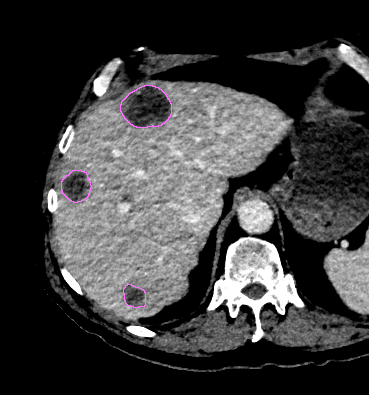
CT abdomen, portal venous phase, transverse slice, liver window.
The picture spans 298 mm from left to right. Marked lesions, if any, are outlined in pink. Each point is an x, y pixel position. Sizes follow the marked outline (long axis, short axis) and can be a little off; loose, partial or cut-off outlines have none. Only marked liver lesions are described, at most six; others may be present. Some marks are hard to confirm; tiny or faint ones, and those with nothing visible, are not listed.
Findings: This slice shows three marked liver lesions. (1) Hypoattenuating lesion, 41 x 34 mm, in the liver, at (147, 106). (2) Round hypoattenuating lesion, 25 x 23 mm, in the right liver lobe, at (76, 186). (3) Hypoattenuating, poorly enhancing lesion, 21 x 17 mm, in the right hepatic lobe, posteriorly, at (135, 297). Lesion 1 is hypoattenuating to the liver parenchyma by about 55 HU (25 versus 80 HU).
Summary: Multiple liver lesions, up to 4.1 cm here. All are hypoattenuating to the liver.